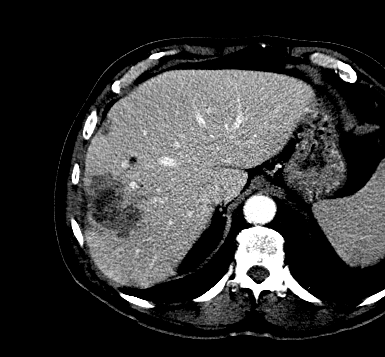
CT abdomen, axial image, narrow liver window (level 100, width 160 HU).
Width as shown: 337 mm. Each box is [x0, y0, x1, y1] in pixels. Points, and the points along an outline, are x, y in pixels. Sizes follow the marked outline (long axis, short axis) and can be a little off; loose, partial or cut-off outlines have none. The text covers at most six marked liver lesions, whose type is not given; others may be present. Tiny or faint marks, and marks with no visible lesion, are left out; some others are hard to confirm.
Three focal liver lesions are marked on this slice. (1) 60 by 42 mm oval hypoattenuating lesion in the right liver lobe, outline 104,174 110,174 123,184 127,194 135,202 136,206 141,212 141,218 139,222 126,236 118,236 114,230 102,229 91,223 89,221 85,210 85,194 91,178 96,175. (2) 11 by 7 mm hypoattenuating lesion in the right lobe, anteriorly, outline 108,123 110,124 109,131 108,133 103,134 101,132 102,128 104,125. (3) 6 mm hypoattenuating focal lesion in the right hepatic lobe, within [130, 157, 135, 163]. At this size, lesion 3 is too small to characterize. Lesion 1 measures about 65 HU against about 105 HU in the liver around it.